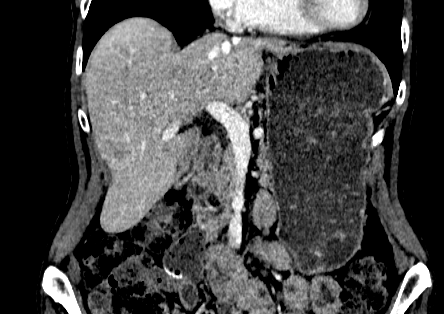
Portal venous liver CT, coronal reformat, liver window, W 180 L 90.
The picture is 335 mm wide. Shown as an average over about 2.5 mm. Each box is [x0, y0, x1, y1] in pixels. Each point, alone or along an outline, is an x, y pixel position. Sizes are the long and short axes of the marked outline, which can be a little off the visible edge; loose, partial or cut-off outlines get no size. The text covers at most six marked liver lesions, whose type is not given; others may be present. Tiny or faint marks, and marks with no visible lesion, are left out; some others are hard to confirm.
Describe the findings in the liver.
There is an ovoid mildly hypoattenuating lesion in the right lobe, measuring about 20 by 14 mm.
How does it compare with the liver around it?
Its attenuation is about 95 HU; the adjacent liver is about 110 HU.
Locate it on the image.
Its outline runs through 107,141 125,143 129,150 129,153 127,156 120,159 111,156 105,148 105,143.